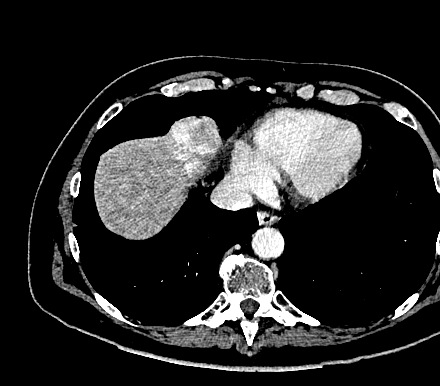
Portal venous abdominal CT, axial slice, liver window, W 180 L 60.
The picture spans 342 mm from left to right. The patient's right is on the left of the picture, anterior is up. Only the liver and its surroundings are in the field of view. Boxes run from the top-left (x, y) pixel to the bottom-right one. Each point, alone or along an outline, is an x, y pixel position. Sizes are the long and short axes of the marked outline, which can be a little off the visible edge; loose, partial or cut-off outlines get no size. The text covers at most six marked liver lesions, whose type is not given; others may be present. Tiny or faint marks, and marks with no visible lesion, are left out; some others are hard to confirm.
Findings: A hyperattenuating mass lesion is seen in the liver, abutting the liver capsule. This slice passes near its upper end. It measures about 100 HU against about 75 HU in the liver around it. It shows heterogeneous contrast enhancement, from about 65 to 140 HU. Location on the image: (197, 140).
Impression: Hyperattenuating mass lesion in the liver.